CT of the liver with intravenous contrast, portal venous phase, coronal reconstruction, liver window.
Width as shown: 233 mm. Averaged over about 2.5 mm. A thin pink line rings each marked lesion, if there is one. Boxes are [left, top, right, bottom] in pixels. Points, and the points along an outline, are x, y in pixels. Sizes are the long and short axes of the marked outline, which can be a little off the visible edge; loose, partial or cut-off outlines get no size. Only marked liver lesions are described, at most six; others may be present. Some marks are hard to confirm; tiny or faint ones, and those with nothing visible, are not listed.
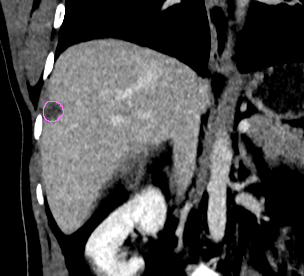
There is a rounded hypoattenuating, poorly enhancing lesion in the right lobe, measuring about 1.5 x 1.4 cm. It is hypoattenuating to the liver parenchyma by about 60 HU (55 versus 115 HU).